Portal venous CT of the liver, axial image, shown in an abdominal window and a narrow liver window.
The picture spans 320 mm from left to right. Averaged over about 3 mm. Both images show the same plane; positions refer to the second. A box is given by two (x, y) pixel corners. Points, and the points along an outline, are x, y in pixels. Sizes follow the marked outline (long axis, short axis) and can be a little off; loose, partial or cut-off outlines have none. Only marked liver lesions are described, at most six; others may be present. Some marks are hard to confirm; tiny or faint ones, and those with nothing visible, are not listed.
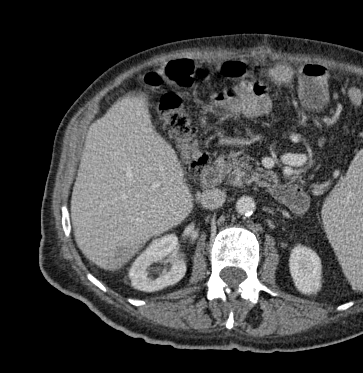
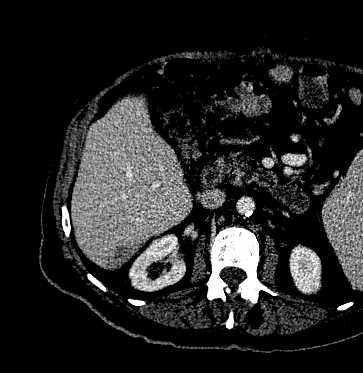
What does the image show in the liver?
There is an oval poorly enhancing, hypoattenuating focal lesion in the right lobe, toward the back. It is larger on the slices above.
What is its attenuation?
It is hypoattenuating to the liver parenchyma by about 30 HU (60 versus 90 HU).
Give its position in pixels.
Position: (122, 253).